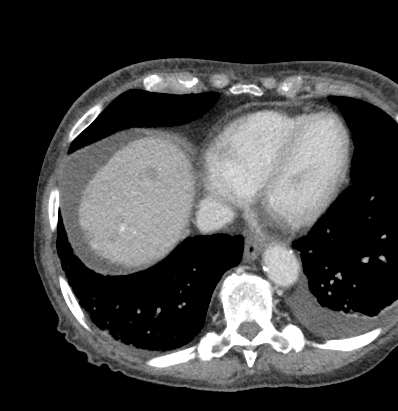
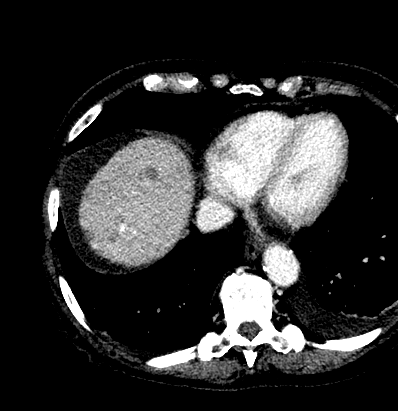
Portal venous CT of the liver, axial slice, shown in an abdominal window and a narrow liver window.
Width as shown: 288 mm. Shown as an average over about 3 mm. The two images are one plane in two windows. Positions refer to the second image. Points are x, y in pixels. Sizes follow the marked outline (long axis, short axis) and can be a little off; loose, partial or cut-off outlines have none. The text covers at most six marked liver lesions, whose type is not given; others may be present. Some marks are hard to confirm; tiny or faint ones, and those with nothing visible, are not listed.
- Findings: There is a hypoattenuating lesion in the liver, measuring about 12 by 9 mm.
- Appearance: It measures about 70 HU against about 105 HU in the liver around it.
- Position: (151, 173).
- Impression: Hypoattenuating lesion in the liver, 1.2 cm on this slice.